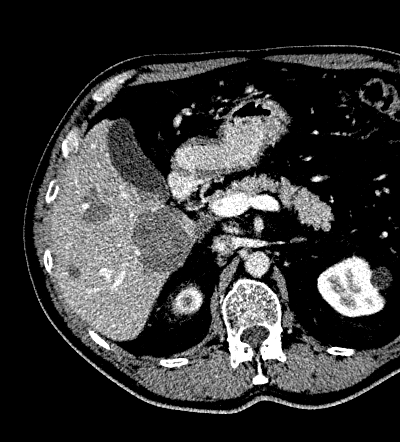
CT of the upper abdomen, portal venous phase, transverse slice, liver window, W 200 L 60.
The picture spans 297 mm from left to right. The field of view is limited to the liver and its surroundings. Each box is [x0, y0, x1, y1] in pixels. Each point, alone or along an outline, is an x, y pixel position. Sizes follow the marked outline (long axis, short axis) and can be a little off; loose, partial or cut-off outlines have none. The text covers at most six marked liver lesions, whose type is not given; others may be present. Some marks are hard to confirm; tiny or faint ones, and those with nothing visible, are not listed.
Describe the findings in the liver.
Three focal liver lesions are marked on this slice. (1) 5.1 x 4.6 cm rounded poorly enhancing, hypoattenuating mass lesion mostly in the right hepatic lobe, subcapsular, outline 158,209 165,209 180,215 191,231 192,242 183,261 176,268 161,273 145,273 139,259 139,250 133,242 131,234 140,213 145,210 153,211. (2) Poorly enhancing, hypoattenuating lesion in the right hepatic lobe, at (98, 208). (3) 1.1 x 0.9 cm hypoattenuating focal lesion in the right lobe, outline 72,265 77,267 80,272 79,276 75,278 71,277 67,271 68,267.
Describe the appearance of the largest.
Lesion 1 measures about 50 HU against about 85 HU in the liver around it.